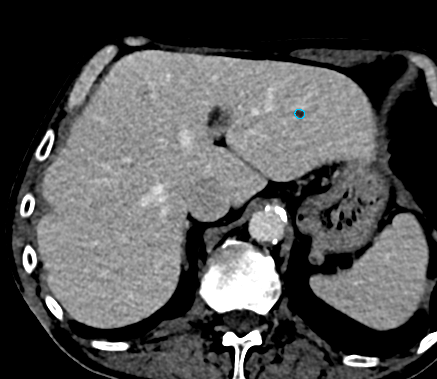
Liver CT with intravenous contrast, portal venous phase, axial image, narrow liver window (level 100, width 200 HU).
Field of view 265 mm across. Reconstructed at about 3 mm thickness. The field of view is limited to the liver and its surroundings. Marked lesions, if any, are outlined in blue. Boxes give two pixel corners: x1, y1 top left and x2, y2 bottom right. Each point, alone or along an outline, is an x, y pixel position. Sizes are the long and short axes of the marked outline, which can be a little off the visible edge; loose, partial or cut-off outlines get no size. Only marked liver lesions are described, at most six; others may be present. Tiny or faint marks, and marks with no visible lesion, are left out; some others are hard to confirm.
On this image: There is a hypoattenuating lesion in the left hepatic lobe, measuring about 5 mm. It is too small to characterize.
Summary: Hypoattenuating lesion in the left hepatic lobe, 5 mm on this slice.